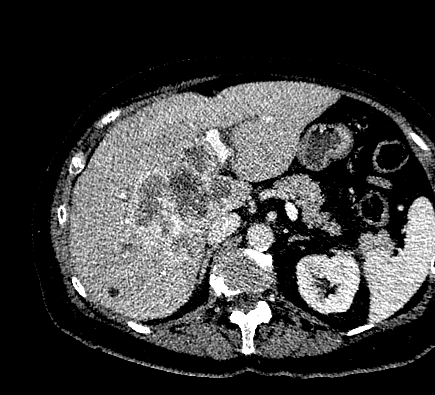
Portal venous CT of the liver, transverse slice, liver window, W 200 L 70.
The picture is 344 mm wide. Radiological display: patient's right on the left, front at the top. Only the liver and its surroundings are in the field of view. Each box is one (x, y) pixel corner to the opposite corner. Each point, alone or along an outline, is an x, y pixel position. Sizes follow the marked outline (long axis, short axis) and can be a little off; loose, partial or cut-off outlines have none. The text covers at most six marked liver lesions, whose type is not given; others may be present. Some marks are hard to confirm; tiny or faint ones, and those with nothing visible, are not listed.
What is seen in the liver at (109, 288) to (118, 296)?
Hypoattenuating focal lesion in the right hepatic lobe, toward the back, about 8 mm. It is too small to characterize.
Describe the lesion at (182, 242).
Hypoattenuating lesion in the right lobe. It measures about 65 HU against about 105 HU in the liver around it.
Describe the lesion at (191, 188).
Hypoattenuating mass lesion in the liver, about 82 x 51 mm overall. It measures about 60 HU against about 100 HU in the liver around it. It enhances only in part, measuring from about 25 to 105 HU. It may consist of adjoining lesions.